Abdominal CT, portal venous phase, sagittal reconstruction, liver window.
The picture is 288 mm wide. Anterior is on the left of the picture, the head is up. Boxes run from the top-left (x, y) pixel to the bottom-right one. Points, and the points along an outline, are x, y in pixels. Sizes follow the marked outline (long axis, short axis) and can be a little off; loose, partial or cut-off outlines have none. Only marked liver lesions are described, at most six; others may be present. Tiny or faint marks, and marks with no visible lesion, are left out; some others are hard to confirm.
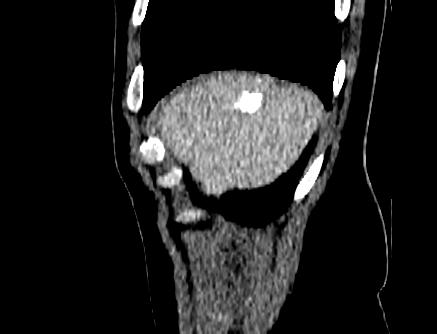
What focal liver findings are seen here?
There is a rounded markedly hyperattenuating lesion in the right lobe, measuring about 1.6 x 1.4 cm.
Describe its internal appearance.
A markedly hyperattenuating focus of over 300 HU lies within it at (255, 99).
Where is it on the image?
Its outline runs through 242,94 258,94 260,97 259,108 257,108 256,111 241,111 238,103.